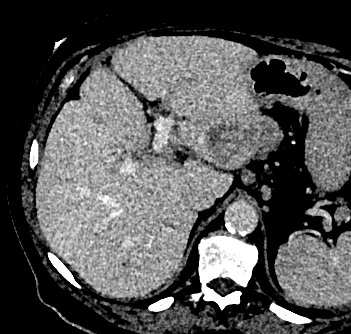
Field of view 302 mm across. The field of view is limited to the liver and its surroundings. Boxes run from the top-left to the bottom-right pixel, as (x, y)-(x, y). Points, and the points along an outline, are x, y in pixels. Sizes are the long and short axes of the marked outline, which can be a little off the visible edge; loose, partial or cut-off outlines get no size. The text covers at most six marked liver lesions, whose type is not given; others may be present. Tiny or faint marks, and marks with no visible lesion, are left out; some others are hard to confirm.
Abdominal CT, axial slice, liver window.
Findings: This slice shows an ovoid hypoattenuating mass in the left lobe, subcapsular, about 65 by 37 mm. It measures about 80 HU against about 100 HU in the liver around it. Outline: (264, 118) (272, 120) (280, 131) (280, 139) (278, 144) (274, 149) (269, 151) (264, 157) (252, 158) (247, 161) (235, 160) (228, 163) (221, 163) (214, 157) (208, 149) (206, 142) (206, 131) (211, 125) (235, 119) (250, 122) (258, 121).
IMPRESSION: Ovoid hypoattenuating mass in the left lobe, 6.5 cm on this slice.